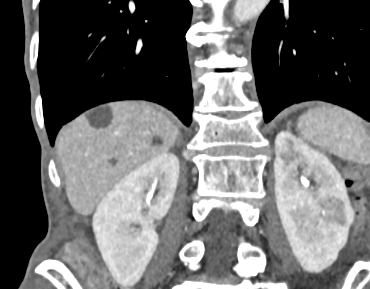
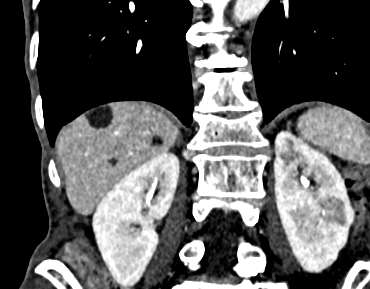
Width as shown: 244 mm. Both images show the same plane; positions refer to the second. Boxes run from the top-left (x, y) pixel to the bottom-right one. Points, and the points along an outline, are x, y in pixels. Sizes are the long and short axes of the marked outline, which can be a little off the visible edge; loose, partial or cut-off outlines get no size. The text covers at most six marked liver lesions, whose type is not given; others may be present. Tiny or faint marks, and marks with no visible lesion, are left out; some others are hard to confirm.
Portal venous CT of the liver, coronal reformat, shown in an abdominal window and a narrow liver window.
Description: This plane shows three marked liver lesions. (1) 17 by 15 mm round hypoattenuating lesion in the right liver lobe, within (86, 106) to (111, 128). (2) Hypoattenuating lesion, 8 mm, in the right hepatic lobe, within (152, 135) to (162, 146). (3) 6 mm hypoattenuating lesion in the right lobe, within (109, 158) to (117, 166). Lesions 2 and 3 are too small to characterize. Lesion 1 is hypoattenuating to the liver parenchyma by about 105 HU (20 versus 125 HU). It is well defined.
IMPRESSION: Multiple liver lesions in the right lobe, up to 1.7 cm here. All are hypoattenuating to the liver.